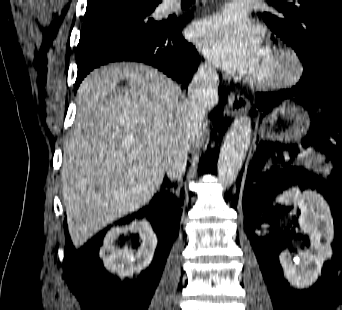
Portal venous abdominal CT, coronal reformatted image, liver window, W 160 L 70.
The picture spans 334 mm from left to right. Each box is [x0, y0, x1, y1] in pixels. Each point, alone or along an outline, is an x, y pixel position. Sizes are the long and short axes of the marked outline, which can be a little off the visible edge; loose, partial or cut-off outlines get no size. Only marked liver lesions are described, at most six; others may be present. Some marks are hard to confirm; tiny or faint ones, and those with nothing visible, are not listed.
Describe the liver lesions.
A hypoattenuating, poorly enhancing focal lesion is seen in the right liver lobe.
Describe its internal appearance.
It is hypoattenuating to the liver parenchyma by about 35 HU (50 versus 85 HU).
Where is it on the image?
Location on the image: (122, 86).